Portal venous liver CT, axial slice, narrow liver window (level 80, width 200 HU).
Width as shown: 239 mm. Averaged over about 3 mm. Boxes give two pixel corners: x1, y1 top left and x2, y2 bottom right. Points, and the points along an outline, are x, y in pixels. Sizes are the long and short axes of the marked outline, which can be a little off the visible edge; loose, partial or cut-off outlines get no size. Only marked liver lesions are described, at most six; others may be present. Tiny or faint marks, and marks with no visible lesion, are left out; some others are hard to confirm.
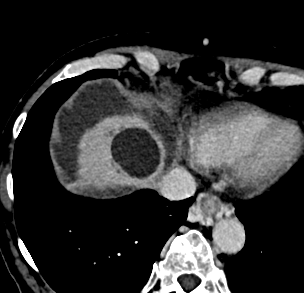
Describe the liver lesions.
There is a rounded hypoattenuating lesion in the liver, measuring about 4.1 x 3.4 cm.
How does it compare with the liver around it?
It measures about 10 HU against about 90 HU in the liver around it. It is well circumscribed.
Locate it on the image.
It lies within x1=112 y1=128 x2=159 y2=177.